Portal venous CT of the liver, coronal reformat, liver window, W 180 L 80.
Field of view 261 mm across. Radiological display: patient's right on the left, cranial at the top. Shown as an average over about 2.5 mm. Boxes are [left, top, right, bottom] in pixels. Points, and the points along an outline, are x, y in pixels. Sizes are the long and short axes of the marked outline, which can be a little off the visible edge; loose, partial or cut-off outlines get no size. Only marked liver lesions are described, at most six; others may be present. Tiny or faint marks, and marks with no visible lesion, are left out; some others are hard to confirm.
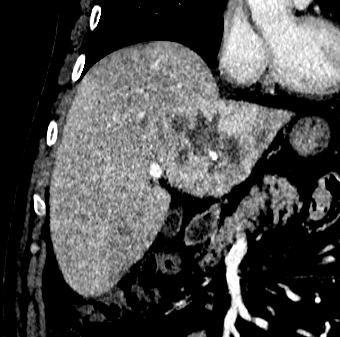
Description: This plane shows three marked areas, which belong to two liver lesions. (1a) Large hypoattenuating part mostly in the left hepatic lobe, at (202, 137). (2) Hypoattenuating lesion, in the left hepatic lobe, at (260, 132). (1b) 9 by 7 mm hypoattenuating part in the liver, outline 160,133 166,134 167,141 164,144 158,138 158,135. Part 1a's attenuation is about 60 HU; the adjacent liver is about 100 HU. It enhances only in part, measuring from about 30 to 100 HU. It could be a cluster of lesions or two adjacent lesions that have merged.
Conclusion: Multiple liver lesions. All are hypoattenuating to the liver.